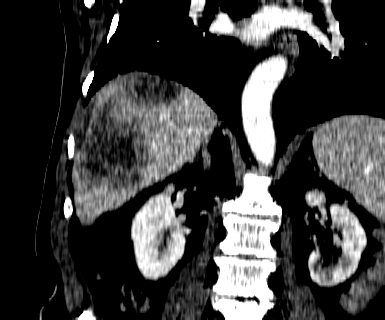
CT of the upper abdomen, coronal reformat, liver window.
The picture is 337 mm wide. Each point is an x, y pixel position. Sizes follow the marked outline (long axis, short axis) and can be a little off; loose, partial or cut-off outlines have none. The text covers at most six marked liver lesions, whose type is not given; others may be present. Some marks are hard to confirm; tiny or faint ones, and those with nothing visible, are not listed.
Two marked liver lesions are seen on this plane. (1) Hypoattenuating mass lesion, 83 x 64 mm, in the right hepatic lobe, at (113, 154). (2) Ovoid hypoattenuating mass lesion, 49 x 28 mm, in the right hepatic lobe, subcapsular, at (142, 89). Lesion 1 measures about 55 HU against about 105 HU in the liver around it. It is heterogeneous, ranging from about 25 to 85 HU.